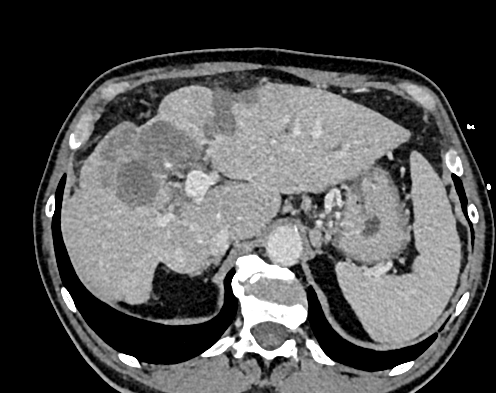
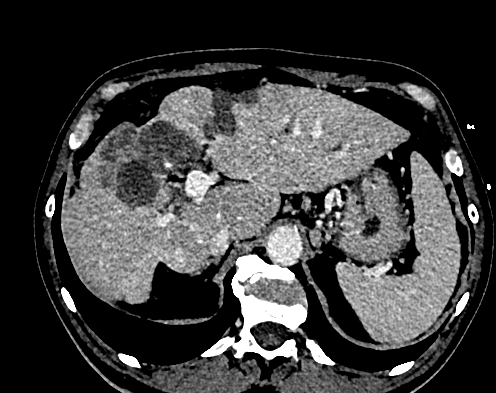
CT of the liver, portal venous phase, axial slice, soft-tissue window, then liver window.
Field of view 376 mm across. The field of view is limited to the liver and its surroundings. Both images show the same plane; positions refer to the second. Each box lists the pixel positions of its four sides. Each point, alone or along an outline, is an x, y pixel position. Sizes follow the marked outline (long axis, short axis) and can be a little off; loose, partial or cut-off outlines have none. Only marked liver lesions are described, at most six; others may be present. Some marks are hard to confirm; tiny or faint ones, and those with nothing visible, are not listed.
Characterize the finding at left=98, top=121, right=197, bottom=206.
Lobulated hypoattenuating mass mostly in the right hepatic lobe, subcapsular, about 78 by 65 mm overall. It measures about 50 HU against about 100 HU in the liver around it. It enhances only in part, measuring from about 25 to 85 HU. It may consist of adjoining lesions.
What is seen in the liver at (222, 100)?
Poorly enhancing, hypoattenuating mass mostly in the left hepatic lobe, subcapsular, about 51 by 22 mm overall. It is hypoattenuating to the liver parenchyma by about 60 HU (45 versus 105 HU). Its outline is notched, as when neighboring lesions touch. It is well circumscribed.